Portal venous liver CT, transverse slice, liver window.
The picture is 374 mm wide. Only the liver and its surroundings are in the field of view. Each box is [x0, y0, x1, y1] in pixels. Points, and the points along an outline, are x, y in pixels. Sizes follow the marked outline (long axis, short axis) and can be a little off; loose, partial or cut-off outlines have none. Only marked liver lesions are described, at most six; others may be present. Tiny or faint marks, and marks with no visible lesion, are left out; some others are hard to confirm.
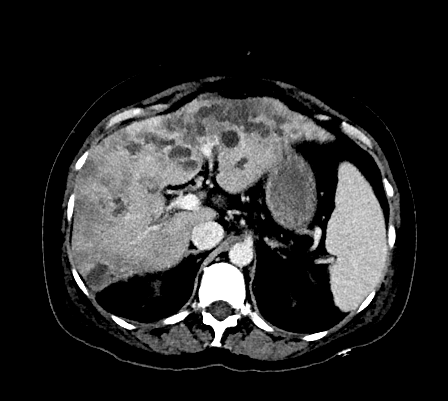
FINDINGS: This slice shows at least five marked liver lesions. (1) Large hypoattenuating lesion, mostly in the left hepatic lobe, at (177, 138). (2) Lobulated hypoattenuating mass, in the right lobe, posteriorly, abutting the liver capsule, at (108, 269). This slice passes near its lower end. (3) Poorly enhancing, hypoattenuating mass lesion in the right lobe, at (118, 204). This slice passes near its upper end. (4) 1.8 x 1.6 cm rounded hypoattenuating focal lesion in the left lobe, within [220, 129, 239, 147]. (5) 1.1 x 0.7 cm ovoid hypoattenuating lesion in the left hepatic lobe, within [236, 158, 247, 168]. Lesion 1 is hypoattenuating to the liver parenchyma by about 35 HU (45 versus 80 HU). It enhances only in part, measuring from about 20 to 85 HU. It may consist of adjoining lesions.
Summary: Multiple liver lesions in both lobes. All are hypoattenuating to the liver.